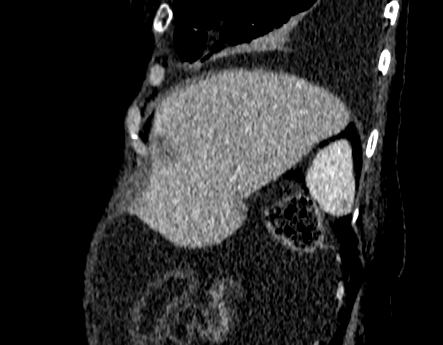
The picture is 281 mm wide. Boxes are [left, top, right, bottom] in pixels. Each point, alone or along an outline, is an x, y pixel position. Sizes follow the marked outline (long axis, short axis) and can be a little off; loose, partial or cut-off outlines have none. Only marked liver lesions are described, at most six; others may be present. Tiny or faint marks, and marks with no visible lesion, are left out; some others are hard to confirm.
CT of the upper abdomen with intravenous contrast, portal venous phase, sagittal reformatted image, liver window, W 200 L 90.
Two marked liver lesions are seen on this plane. (1) 20 by 15 mm ovoid hypoattenuating lesion in the liver, within [154, 136, 177, 164]. (2) Hypoattenuating lesion, in the right hepatic lobe, at (240, 204). Lesion 1 is hypoattenuating to the liver parenchyma by about 30 HU (75 versus 105 HU).